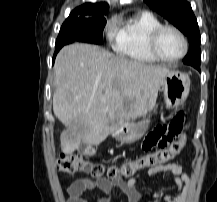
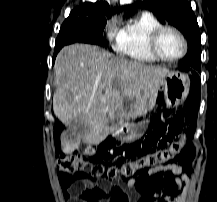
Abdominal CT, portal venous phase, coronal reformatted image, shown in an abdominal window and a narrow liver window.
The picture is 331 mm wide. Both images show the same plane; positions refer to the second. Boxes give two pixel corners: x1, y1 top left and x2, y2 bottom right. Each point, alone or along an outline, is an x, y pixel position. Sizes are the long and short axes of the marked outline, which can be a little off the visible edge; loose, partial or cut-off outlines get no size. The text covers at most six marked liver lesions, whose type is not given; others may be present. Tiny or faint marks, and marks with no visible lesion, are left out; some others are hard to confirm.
On this image: This plane shows at least six marked areas, which belong to at least four liver lesions. (1a) Large slightly hypoattenuating part, mostly in the left hepatic lobe, at (126, 109). (1b) 47 x 36 mm hypoattenuating part mainly in the right lobe, within x1=63 y1=116 x2=89 y2=142. (2) 17 x 15 mm hypoattenuating lesion in the right liver lobe, within x1=65 y1=91 x2=74 y2=101. (1c) Hypoattenuating part in the left lobe, at (147, 104). (3) Oval hypoattenuating lesion, 11 x 7 mm, in the left lobe, within x1=140 y1=89 x2=144 y2=95. (4) Hypoattenuating lesion, 4 mm, in the liver, within x1=102 y1=91 x2=104 y2=92. At this size, lesion 4 is too small to characterize. Part 1a measures about 75 HU against about 90 HU in the liver around it. Its outline is notched, as when neighboring lesions touch.
Summary: Multiple liver lesions in both lobes. All are hypoattenuating to the liver.